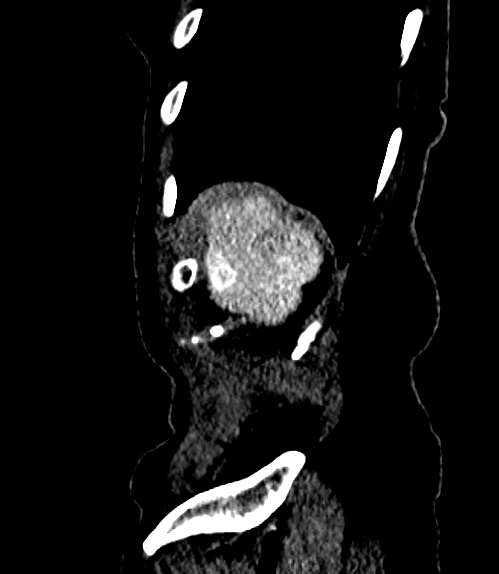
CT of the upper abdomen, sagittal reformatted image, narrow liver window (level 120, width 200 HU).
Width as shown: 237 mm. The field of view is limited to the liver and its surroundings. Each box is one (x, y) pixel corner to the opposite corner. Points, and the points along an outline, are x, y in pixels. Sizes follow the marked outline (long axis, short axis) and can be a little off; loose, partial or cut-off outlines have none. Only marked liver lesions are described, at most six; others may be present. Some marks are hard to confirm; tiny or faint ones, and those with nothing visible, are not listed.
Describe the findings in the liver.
This plane shows a hyperattenuating lesion in the right hepatic lobe.
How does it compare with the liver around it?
It is hyperattenuating to the liver parenchyma by about 40 HU (185 versus 145 HU).
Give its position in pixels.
Location on the image: (224, 277).